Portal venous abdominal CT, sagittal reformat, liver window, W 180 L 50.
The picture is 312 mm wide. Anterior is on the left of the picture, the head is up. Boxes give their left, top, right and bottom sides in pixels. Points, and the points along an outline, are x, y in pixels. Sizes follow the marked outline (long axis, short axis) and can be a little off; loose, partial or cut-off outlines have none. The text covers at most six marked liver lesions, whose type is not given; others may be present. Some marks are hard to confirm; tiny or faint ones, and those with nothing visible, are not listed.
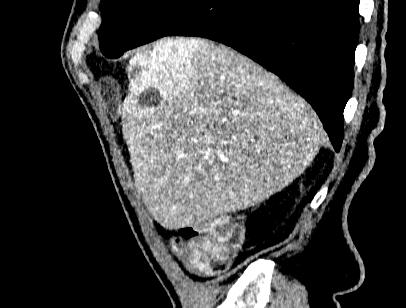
Findings: A hypoattenuating focal lesion is seen in the right liver lobe; it measures about 1.9 x 1.6 cm on this plane. It is hypoattenuating to the liver parenchyma by about 65 HU (30 versus 95 HU). Its margin is well defined. Its edge follows (148, 87) (156, 88) (159, 92) (161, 99) (157, 106) (142, 107) (138, 103) (137, 96) (145, 88).
Impression: Hypoattenuating focal lesion in the right liver lobe, 1.9 cm on this plane.